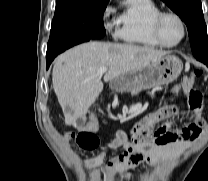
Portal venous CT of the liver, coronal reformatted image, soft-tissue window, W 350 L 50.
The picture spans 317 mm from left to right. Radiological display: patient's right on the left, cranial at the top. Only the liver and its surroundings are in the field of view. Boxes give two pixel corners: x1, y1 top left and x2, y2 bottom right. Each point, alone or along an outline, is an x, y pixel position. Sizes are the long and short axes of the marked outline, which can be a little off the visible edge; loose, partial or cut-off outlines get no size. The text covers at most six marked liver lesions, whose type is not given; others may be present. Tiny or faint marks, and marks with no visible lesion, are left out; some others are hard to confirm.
This plane shows at least four marked liver lesions. (1) Oval hypoattenuating focal lesion in the left lobe, at (112, 49). This plane passes near its edge. (2) Hypoattenuating, poorly enhancing focal lesion, 21 by 15 mm, in the right lobe, within x1=63 y1=105 x2=74 y2=115. (3) Ovoid hypoattenuating focal lesion, 19 by 12 mm, in the left lobe, within x1=135 y1=50 x2=147 y2=57. (4) Hypoattenuating lesion, 4 mm, in the right hepatic lobe, within x1=62 y1=62 x2=63 y2=63. Lesion 4 is too small to characterize. Lesion 1 measures about 75 HU against about 100 HU in the liver around it.